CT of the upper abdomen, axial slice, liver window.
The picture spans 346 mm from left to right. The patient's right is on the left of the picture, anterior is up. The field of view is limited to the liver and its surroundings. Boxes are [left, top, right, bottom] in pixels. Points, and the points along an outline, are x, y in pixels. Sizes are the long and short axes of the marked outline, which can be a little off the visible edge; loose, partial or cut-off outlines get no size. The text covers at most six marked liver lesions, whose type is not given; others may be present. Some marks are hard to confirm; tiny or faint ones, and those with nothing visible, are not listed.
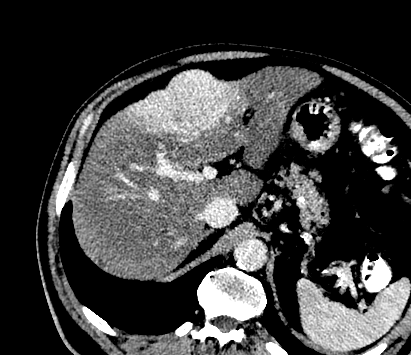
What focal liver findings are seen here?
This slice shows a mass lesion in the left lobe, subcapsular.
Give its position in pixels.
Position: (192, 95).